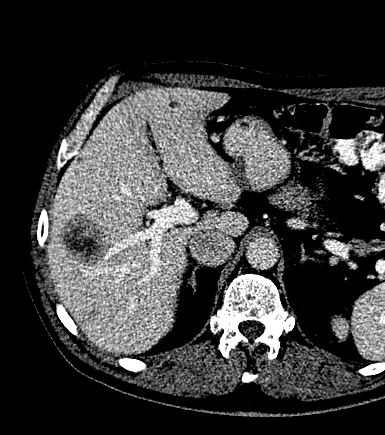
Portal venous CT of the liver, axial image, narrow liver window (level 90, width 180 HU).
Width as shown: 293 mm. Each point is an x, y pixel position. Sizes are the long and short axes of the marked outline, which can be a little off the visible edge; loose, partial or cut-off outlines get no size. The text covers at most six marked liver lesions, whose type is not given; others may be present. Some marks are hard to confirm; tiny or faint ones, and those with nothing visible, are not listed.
Findings: This slice shows two marked liver lesions. (1) 3.9 x 3.1 cm hypoattenuating mass in the right liver lobe, at (84, 240). (2) Hypoattenuating focal lesion, 0.5 cm, in the liver, at (172, 104). At this size, lesion 2 is too small to characterize. Lesion 1's attenuation is about 60 HU; the adjacent liver is about 115 HU. It enhances only in part, measuring from about 15 to 90 HU.
Summary: Two liver lesions, the largest 3.9 cm on this slice.